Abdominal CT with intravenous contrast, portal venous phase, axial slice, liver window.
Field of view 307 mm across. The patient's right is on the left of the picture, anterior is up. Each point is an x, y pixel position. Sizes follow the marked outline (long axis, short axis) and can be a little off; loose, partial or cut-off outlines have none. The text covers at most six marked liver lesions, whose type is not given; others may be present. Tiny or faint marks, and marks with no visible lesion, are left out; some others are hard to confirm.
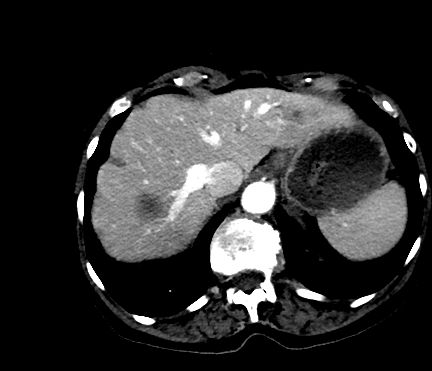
{"findings": "Two focal liver lesions are marked on this slice. (1) Round hypoattenuating focal lesion, 23 x 22 mm, in the right hepatic lobe, at (152, 207). (2) Hypoattenuating lesion, in the left lobe, at (293, 115). This slice passes near its upper end.", "appearance": "Lesion 1's attenuation is about 75 HU; the adjacent liver is about 110 HU.", "impression": "Two liver lesions in both lobes on this slice."}